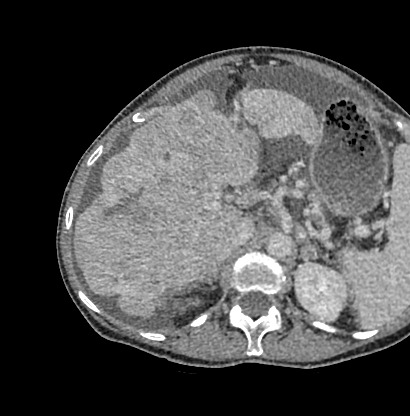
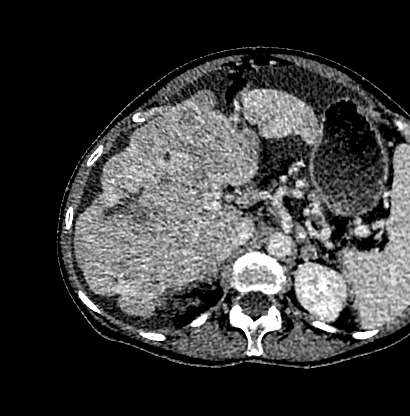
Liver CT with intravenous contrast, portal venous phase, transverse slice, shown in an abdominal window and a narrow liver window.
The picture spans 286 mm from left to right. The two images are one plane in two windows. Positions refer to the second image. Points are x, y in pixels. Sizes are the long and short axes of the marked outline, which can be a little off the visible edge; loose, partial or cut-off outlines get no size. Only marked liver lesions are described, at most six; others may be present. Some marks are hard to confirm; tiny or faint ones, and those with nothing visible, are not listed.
FINDINGS: This slice shows at least two marked liver lesions. (1) Hypoattenuating lesion in the right hepatic lobe, at (141, 215). It is larger on the slices above. (2) Round hypoattenuating focal lesion, 1.2 x 1.1 cm, in the liver, at (187, 117). Lesion 1 is hypoattenuating to the liver parenchyma by about 30 HU (70 versus 100 HU). It enhances only in part, measuring from about 30 to 105 HU.
IMPRESSION: Multiple liver lesions.